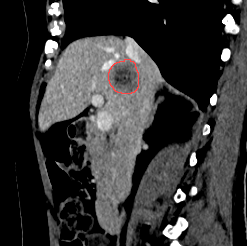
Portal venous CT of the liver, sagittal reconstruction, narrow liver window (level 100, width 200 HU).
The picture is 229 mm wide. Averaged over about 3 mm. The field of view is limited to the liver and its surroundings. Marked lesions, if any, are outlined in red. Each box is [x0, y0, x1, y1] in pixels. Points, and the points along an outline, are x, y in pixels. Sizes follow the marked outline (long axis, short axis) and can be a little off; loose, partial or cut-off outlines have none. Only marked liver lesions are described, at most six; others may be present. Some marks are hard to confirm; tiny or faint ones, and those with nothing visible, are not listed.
Description: A rounded hypoattenuating mass is seen in the liver; it measures about 31 by 27 mm on this plane. It measures about 70 HU against about 110 HU in the liver around it.
IMPRESSION: Rounded hypoattenuating mass in the liver, 3.1 cm on this plane.